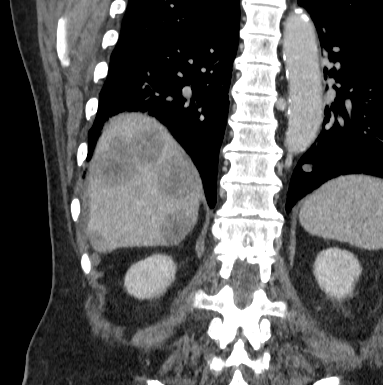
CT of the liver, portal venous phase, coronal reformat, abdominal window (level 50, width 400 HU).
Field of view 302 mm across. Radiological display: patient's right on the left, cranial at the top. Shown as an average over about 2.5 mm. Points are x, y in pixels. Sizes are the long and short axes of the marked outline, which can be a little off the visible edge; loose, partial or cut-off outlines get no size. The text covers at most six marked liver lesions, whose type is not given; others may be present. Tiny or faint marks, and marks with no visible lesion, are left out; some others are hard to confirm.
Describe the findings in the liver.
There are three marked areas on this plane; they are parts of two liver lesions. (1a) Hypoattenuating, poorly enhancing part in the right lobe, subcapsular, 87 by 41 mm overall, at (117, 164). (1b) 31 by 22 mm oval poorly enhancing, hypoattenuating part in the right hepatic lobe, at (177, 224). (2) Oval poorly enhancing, hypoattenuating focal lesion, in the right lobe, at (97, 240). Only its margin lies in this plane.
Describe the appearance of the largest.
Part 1a measures about 60 HU against about 95 HU in the liver around it. It may consist of adjoining lesions.